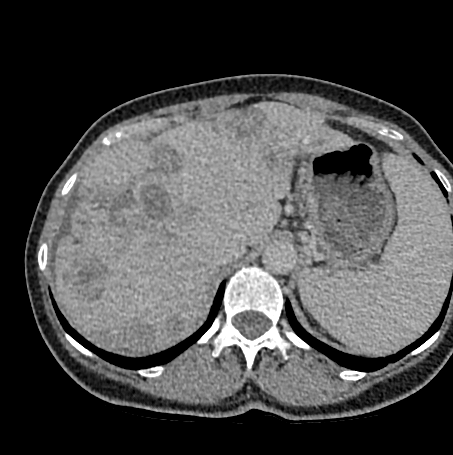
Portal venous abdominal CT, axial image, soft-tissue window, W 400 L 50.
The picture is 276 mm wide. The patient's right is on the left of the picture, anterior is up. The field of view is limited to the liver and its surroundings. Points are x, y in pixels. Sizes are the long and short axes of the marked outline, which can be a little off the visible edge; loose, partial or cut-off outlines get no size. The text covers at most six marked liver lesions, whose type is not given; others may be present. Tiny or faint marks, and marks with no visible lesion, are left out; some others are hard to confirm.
On this image: There are at least eight marked areas on this slice; they are parts of at least five liver lesions. (1a) Large hypoattenuating part mostly in the right hepatic lobe, at (147, 207). (1b) 29 by 27 mm round hypoattenuating part in the right lobe, at (86, 277). (2a) Rounded hypoattenuating part, 28 by 26 mm, in the left liver lobe, subcapsular, at (249, 128). (3) Hypoattenuating lesion, 14 by 14 mm, in the right liver lobe, at (174, 327). (2b) 14 by 10 mm hypoattenuating, poorly enhancing part in the left liver lobe, at (274, 159). (4) Hypoattenuating lesion, in the right liver lobe, at (143, 328). Part 1a's attenuation is about 60 HU; the adjacent liver is about 90 HU. It enhances only in part, measuring from about 25 to 95 HU. It could be a cluster of lesions or two adjacent lesions that have merged.
IMPRESSION: Multiple liver lesions in both lobes. All are hypoattenuating to the liver.